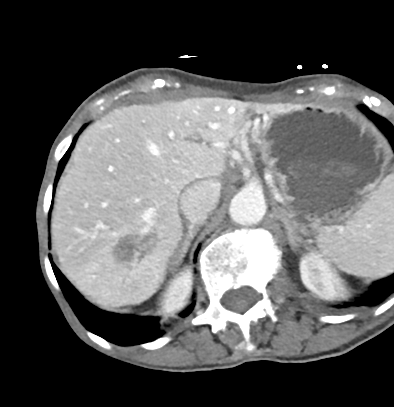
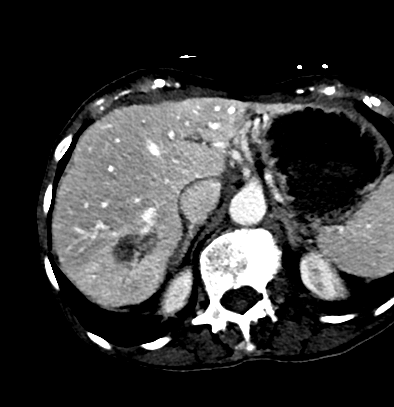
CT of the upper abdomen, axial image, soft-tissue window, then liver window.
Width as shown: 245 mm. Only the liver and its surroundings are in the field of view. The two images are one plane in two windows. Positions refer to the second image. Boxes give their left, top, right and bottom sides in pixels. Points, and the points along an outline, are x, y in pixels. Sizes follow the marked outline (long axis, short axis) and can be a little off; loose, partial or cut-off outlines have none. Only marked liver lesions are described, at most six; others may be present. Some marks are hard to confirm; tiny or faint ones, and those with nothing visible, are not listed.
This slice shows two marked liver lesions. (1) 29 by 17 mm ovoid hypoattenuating lesion in the right lobe, outline (148, 234) (153, 234) (156, 238) (156, 242) (144, 256) (129, 264) (124, 264) (116, 260) (113, 250) (121, 238) (129, 235) (144, 236). (2) Hypoattenuating lesion in the left lobe, at (249, 114). It is larger on the slices above. Lesion 1 is hypoattenuating to the liver parenchyma by about 60 HU (80 versus 140 HU). Its attenuation is heterogeneous, from about 55 to 115 HU.